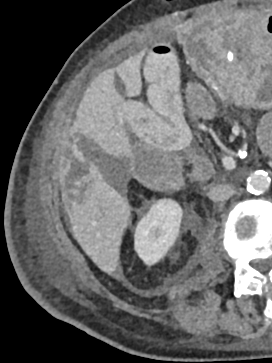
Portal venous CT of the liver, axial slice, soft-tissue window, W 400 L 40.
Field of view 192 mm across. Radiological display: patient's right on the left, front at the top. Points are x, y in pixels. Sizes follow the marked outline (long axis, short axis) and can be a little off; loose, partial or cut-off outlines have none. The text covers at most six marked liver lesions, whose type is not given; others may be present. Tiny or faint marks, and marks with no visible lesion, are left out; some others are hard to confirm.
- Findings: There is a hypoattenuating lesion in the right hepatic lobe, measuring about 3.4 x 1.8 cm.
- Appearance: Its attenuation is about 50 HU; the adjacent liver is about 95 HU. It enhances only in part, measuring from about 20 to 95 HU.
- Impression: Hypoattenuating lesion, 3.4 cm, in the right hepatic lobe.